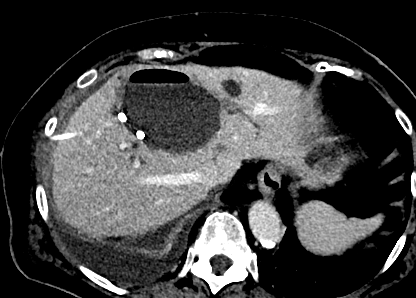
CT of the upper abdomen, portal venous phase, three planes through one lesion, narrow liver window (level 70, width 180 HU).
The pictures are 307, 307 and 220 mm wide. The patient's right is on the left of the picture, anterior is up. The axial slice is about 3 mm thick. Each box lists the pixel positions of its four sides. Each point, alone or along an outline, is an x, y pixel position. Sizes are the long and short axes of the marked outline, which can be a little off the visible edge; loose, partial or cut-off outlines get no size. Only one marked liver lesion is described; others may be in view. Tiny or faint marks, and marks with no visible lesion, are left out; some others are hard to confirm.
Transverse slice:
There is a hypoattenuating lesion in the liver, measuring about 7.8 x 5.7 cm. Its attenuation is about 20 HU; the adjacent liver is about 85 HU. Its attenuation is heterogeneous. It contains markedly hyperattenuating material (over 1000 HU) at (140, 134). Outline: (142, 67) (162, 68) (173, 70) (177, 73) (182, 73) (189, 79) (193, 86) (213, 95) (221, 105) (221, 121) (216, 132) (210, 138) (191, 149) (165, 150) (150, 145) (131, 131) (122, 121) (120, 115) (120, 98) (127, 77) (134, 70).
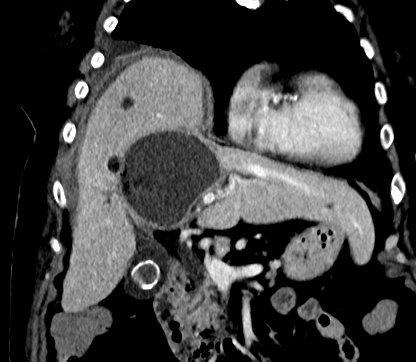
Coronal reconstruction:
7.5 x 7.0 cm. Its outline runs through (151, 131) (182, 131) (193, 135) (202, 140) (204, 145) (208, 145) (209, 151) (218, 161) (220, 172) (217, 179) (214, 179) (192, 200) (179, 222) (146, 222) (125, 199) (122, 158) (133, 142).
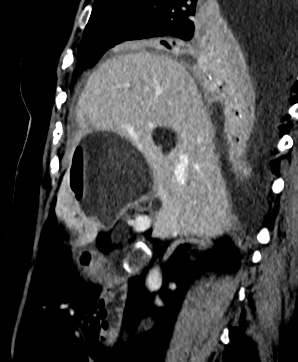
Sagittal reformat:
7.0 x 6.0 cm. Its edge follows (87, 131) (116, 131) (120, 137) (131, 140) (133, 147) (145, 158) (146, 166) (149, 167) (151, 174) (148, 190) (120, 208) (112, 222) (103, 222) (96, 217) (89, 217) (82, 210) (71, 189) (70, 167) (73, 152).
Conclusion: The lesion has a longest axial diameter of 84 mm over all slices, spans 68 mm from top to bottom and holds about 140 mL.